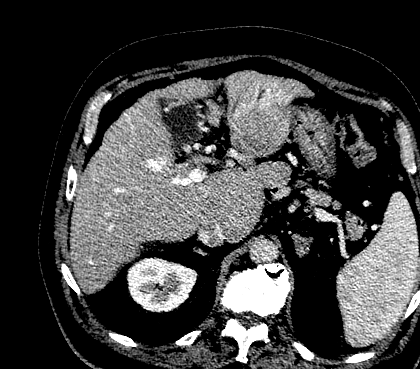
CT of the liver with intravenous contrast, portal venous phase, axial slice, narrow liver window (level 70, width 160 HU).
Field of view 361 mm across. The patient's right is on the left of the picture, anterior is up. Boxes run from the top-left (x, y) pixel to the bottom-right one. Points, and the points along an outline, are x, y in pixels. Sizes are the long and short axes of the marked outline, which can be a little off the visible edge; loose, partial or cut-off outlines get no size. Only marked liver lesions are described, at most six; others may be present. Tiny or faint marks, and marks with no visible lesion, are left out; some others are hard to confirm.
{"findings": "A mass lesion with heterogeneous enhancement is seen in the left liver lobe.", "appearance": "It may consist of adjoining lesions.", "position": "(257, 120).", "impression": "Mass lesion with heterogeneous enhancement in the left liver lobe on this slice."}